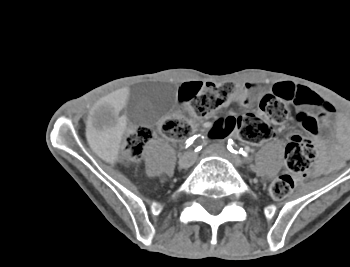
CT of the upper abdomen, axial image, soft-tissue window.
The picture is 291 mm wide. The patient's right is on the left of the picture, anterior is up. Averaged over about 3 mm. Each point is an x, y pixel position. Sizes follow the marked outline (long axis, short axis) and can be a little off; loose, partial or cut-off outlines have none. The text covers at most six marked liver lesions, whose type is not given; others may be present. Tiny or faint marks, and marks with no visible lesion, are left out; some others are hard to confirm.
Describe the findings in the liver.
Rounded hypoattenuating focal lesion in the right liver lobe, about 24 x 22 mm.
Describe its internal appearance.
It is hypoattenuating to the liver parenchyma by about 50 HU (50 versus 100 HU).